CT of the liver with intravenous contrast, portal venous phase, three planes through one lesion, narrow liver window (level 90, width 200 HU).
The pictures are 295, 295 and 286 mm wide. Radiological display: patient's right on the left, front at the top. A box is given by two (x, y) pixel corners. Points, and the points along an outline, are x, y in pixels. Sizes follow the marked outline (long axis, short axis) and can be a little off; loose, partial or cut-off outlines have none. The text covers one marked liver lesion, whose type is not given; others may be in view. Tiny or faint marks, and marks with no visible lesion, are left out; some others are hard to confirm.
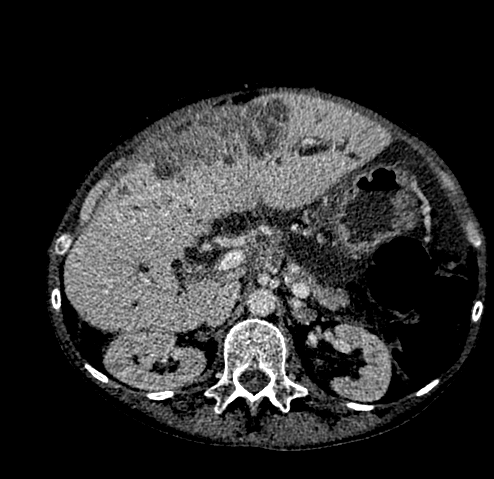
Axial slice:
There is a hypoattenuating mass lesion mainly in the left lobe, measuring about 89 by 34 mm. It is hypoattenuating to the liver parenchyma by about 30 HU (70 versus 100 HU). Its bounding box is (153, 99)-(289, 179).
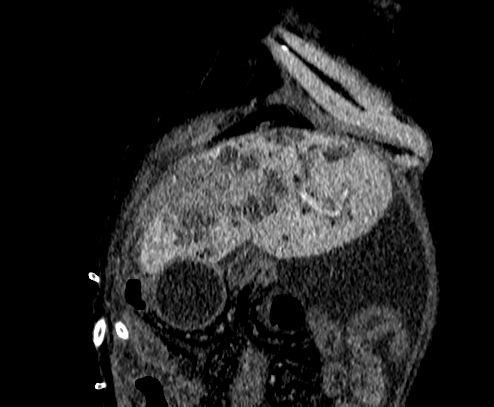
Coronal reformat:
It lies at (197, 196).
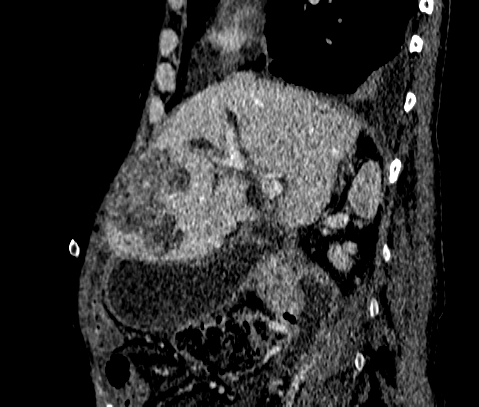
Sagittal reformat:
Location on the image: (142, 211).
Conclusion: Hypoattenuating mass lesion mainly in the left lobe.